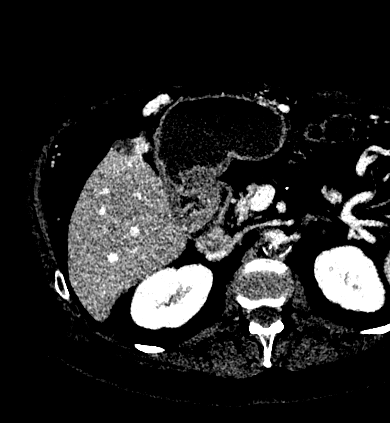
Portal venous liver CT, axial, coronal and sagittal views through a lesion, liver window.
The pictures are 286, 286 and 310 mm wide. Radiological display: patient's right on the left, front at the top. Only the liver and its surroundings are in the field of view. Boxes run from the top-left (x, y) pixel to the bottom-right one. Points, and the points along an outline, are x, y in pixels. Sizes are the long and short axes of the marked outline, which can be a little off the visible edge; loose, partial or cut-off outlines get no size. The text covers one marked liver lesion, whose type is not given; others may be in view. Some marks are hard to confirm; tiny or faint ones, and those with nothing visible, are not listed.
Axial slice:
Hypoattenuating, poorly enhancing lesion in the right hepatic lobe, toward the front, about 1.6 x 1.3 cm. Its attenuation is about 55 HU; the adjacent liver is about 120 HU. Outline: 121,138 127,138 133,142 134,150 132,154 125,155 114,149 114,143.
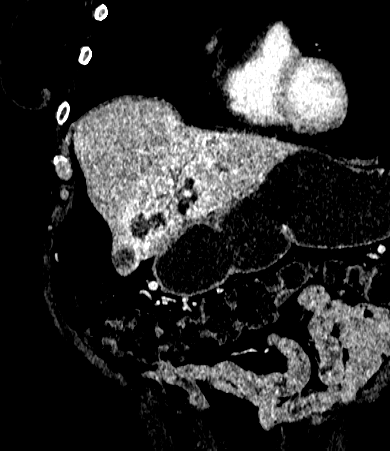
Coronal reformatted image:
1.7 x 1.6 cm. Outline: 122,246 130,247 133,251 134,263 131,267 121,267 120,265 116,265 114,263 114,254 118,248.
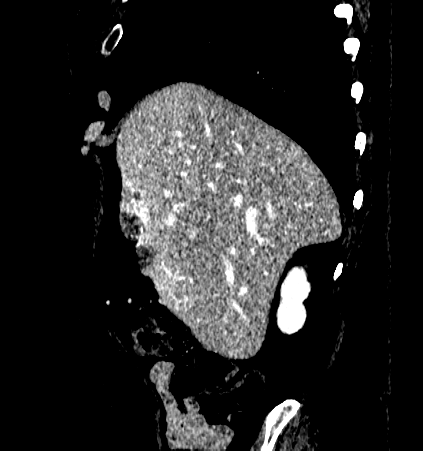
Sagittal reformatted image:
1.7 x 1.4 cm. Outline: 140,246 151,247 155,253 154,260 148,267 143,268 139,264 138,250.
IMPRESSION: The lesion spans 16 mm transverse, 13 mm anteroposterior and 17 mm craniocaudal, volume about 1.8 mL.